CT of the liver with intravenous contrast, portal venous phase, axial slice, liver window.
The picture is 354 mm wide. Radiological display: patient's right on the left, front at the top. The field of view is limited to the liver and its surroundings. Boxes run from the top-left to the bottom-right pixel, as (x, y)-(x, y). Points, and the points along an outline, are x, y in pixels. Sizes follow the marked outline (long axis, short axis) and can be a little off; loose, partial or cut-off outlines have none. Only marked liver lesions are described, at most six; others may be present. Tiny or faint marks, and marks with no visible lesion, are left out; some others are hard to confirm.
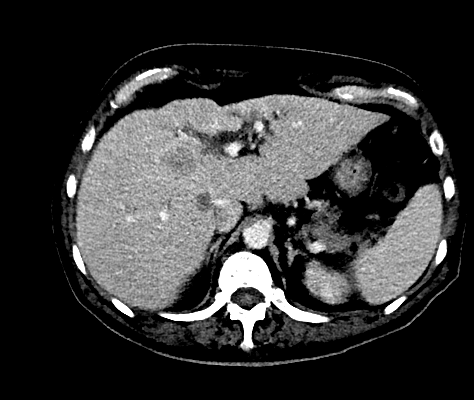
FINDINGS: This slice shows two marked liver lesions. (1) 2.6 x 2.0 cm hypoattenuating lesion in the liver, within (161, 147)-(195, 174). (2) 1.4 x 1.2 cm hypoattenuating focal lesion in the liver, within (196, 193)-(210, 210). Lesion 1 is hypoattenuating to the liver parenchyma by about 20 HU (85 versus 105 HU).
Summary: Two liver lesions, the largest 2.6 cm on this slice.